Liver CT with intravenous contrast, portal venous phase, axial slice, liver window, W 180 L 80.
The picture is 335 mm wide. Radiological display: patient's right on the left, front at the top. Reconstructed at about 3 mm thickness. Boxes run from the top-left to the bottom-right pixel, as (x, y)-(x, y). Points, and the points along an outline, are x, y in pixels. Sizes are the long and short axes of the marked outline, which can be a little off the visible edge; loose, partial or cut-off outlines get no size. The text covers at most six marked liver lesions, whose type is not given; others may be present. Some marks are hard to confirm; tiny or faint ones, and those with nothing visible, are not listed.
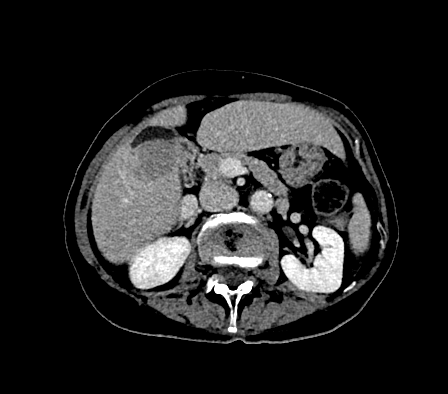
On this image: Oval slightly hypoattenuating mass in the liver. This slice passes near its lower end. It measures about 75 HU against about 90 HU in the liver around it. Position: (158, 159).
Conclusion: Oval slightly hypoattenuating mass in the liver on this slice.